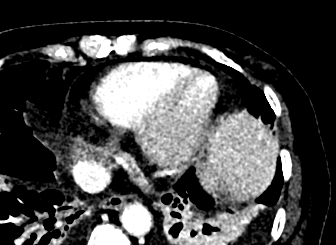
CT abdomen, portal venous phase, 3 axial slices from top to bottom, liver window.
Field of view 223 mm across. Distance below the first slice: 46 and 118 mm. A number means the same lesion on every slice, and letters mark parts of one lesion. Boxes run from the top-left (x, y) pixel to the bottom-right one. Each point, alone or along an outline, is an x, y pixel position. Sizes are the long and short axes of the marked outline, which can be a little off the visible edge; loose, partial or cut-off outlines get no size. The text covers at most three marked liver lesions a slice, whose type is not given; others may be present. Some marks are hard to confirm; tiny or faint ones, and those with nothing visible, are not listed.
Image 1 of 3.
No focal liver lesion is marked on this slice.
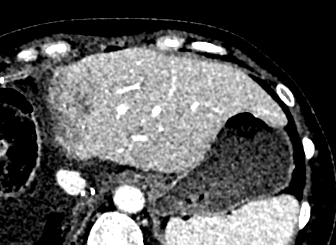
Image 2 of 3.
(1) There is an oval hypoattenuating focal lesion in the liver, measuring about 13 by 10 mm. It is hypoattenuating to the liver parenchyma by about 35 HU (70 versus 105 HU). Location on the image: (75, 93) to (90, 112).
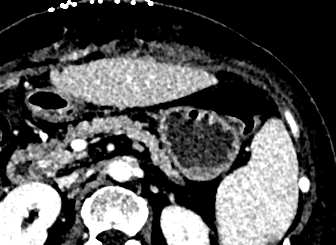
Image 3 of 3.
No marked lesion here.
Impression: The scan holds one marked liver lesion.